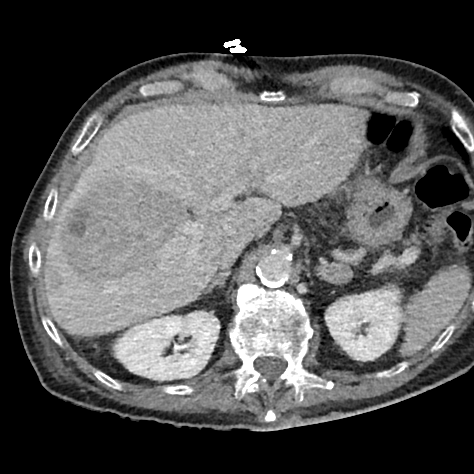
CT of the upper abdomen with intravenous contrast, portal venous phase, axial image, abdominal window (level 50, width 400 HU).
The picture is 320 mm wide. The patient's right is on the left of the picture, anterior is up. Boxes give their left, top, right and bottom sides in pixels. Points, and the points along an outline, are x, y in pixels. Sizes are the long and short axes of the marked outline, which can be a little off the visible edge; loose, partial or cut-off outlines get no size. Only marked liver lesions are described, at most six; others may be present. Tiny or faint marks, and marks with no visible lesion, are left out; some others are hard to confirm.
- Findings: Two focal liver lesions are marked on this slice. (1) Hypoattenuating lesion, 89 by 72 mm, in the right lobe, within left=60, top=176, right=186, bottom=281. (2) 10 by 9 mm round hypoattenuating lesion in the right liver lobe, within left=49, top=273, right=62, bottom=288.
- Appearance: Lesion 1's attenuation is about 95 HU; the adjacent liver is about 125 HU.
- Impression: Multiple liver lesions in the right lobe, up to 8.9 cm here.